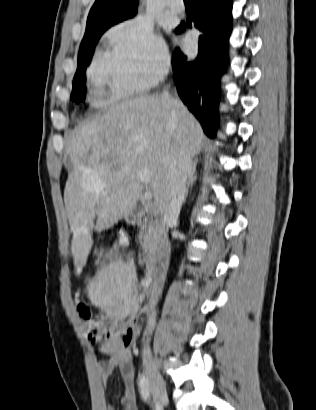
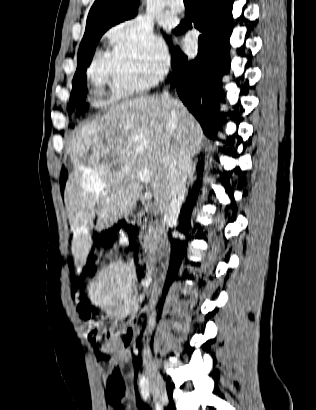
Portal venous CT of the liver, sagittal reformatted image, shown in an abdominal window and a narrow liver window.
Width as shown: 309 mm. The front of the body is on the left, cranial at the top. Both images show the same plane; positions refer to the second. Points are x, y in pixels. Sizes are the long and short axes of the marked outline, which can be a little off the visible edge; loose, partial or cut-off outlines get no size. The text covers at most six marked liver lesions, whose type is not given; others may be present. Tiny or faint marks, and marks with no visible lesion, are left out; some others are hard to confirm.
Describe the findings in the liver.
This plane shows a large heterogeneously enhancing mass lesion in the left liver lobe.
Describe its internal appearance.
Its values run from about 60 to 130 HU. It could be a cluster of lesions or two adjacent lesions that have merged.
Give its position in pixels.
Location on the image: (102, 147).